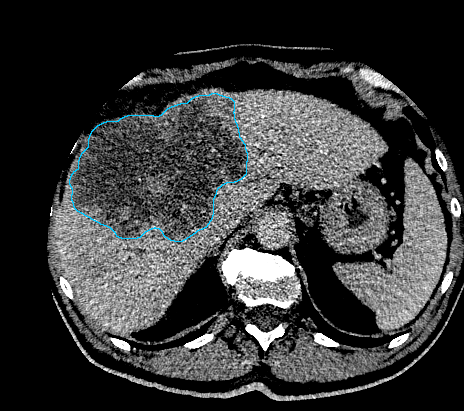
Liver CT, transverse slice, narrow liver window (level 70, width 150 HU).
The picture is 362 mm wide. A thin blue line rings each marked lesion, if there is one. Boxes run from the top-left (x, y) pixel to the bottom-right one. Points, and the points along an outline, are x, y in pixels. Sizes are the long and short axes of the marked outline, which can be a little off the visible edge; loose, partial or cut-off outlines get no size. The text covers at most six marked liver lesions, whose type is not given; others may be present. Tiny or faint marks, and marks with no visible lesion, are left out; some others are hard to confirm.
FINDINGS: A hypoattenuating mass lesion is seen in the liver; it measures about 14.8 x 11.0 cm on this slice. It measures about 35 HU against about 75 HU in the liver around it.
Conclusion: Hypoattenuating mass lesion in the liver, up to 14.8 cm here.